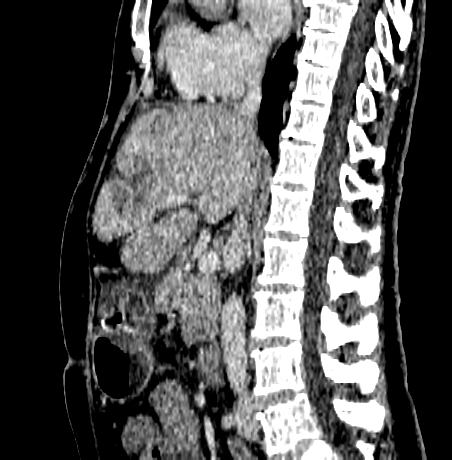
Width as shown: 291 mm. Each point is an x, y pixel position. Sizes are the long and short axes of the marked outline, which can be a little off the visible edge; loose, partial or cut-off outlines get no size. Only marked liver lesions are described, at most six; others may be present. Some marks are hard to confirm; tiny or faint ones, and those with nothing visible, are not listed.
CT of the upper abdomen, portal venous phase, sagittal reformatted image, liver window, W 200 L 70.
Two focal liver lesions are marked on this plane. (1) Lobulated hypoattenuating lesion, in the left liver lobe, at (129, 188). (2) 1.5 x 1.0 cm oval slightly hypoattenuating focal lesion in the left liver lobe, at (159, 124). Lesion 1's attenuation is about 65 HU; the adjacent liver is about 95 HU. It enhances only in part, measuring from about 30 to 95 HU. Its outline is notched, as when neighboring lesions touch.